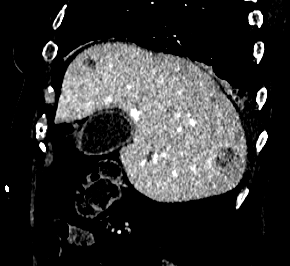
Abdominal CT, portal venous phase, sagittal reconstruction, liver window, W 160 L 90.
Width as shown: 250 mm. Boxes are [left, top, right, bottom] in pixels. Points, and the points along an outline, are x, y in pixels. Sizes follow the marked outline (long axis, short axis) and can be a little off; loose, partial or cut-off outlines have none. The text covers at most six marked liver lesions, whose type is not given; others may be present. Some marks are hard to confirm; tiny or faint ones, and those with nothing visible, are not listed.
Two focal liver lesions are marked on this plane. (1) Hypoattenuating lesion, in the right liver lobe, posteriorly, at (227, 159). (2) Poorly enhancing, hypoattenuating lesion, 11 x 9 mm, in the right lobe, toward the front, outline 86,58 91,58 94,60 94,67 92,69 90,69 84,63 84,59. Lesion 1 is hypoattenuating to the liver parenchyma by about 25 HU (80 versus 105 HU).